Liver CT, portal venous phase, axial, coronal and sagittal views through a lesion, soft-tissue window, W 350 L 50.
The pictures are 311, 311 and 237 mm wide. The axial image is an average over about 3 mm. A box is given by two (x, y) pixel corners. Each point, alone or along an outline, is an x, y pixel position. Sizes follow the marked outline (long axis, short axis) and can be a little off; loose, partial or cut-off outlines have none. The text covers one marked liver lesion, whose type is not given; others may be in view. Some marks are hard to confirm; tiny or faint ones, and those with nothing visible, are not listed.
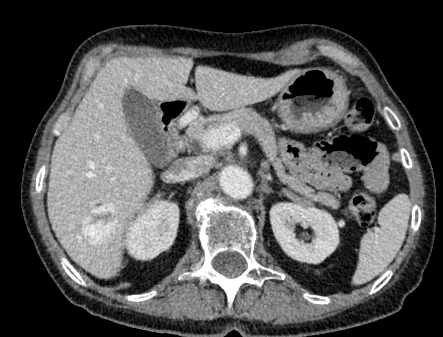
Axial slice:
There is a round lesion with heterogeneous enhancement in the right liver lobe, toward the back, measuring about 33 x 29 mm. Its values run from about 85 to 185 HU. Outline: (106, 205) (114, 205) (117, 209) (119, 234) (114, 241) (108, 244) (90, 245) (82, 236) (81, 219) (92, 208).
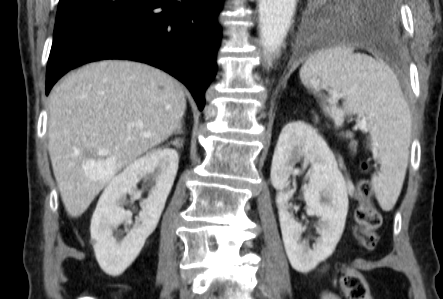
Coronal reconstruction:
Location on the image: (103, 164).
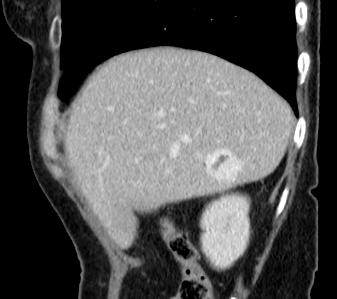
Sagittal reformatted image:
29 x 23 mm. Outline: (216, 150) (229, 150) (237, 157) (242, 158) (245, 167) (239, 169) (234, 181) (222, 181) (220, 178) (209, 173) (207, 170) (205, 158) (210, 152).
Impression: Round lesion with heterogeneous enhancement in the right liver lobe.